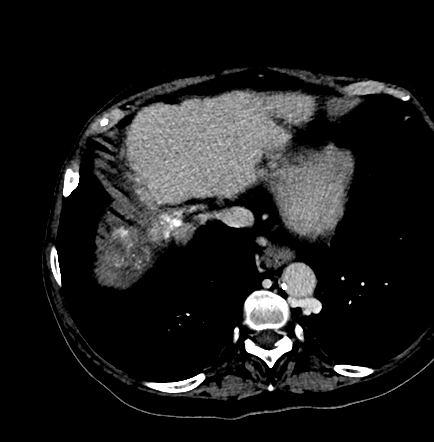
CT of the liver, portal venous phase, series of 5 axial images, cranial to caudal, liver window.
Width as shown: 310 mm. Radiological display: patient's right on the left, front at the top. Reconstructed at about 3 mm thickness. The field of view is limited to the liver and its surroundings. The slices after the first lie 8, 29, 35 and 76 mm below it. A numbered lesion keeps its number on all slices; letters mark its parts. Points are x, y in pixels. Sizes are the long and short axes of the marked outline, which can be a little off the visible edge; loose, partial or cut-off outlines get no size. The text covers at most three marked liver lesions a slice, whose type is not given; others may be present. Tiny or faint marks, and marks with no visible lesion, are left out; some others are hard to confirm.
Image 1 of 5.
(1) A hypoattenuating, poorly enhancing mass is seen in the right liver lobe. It is hypoattenuating to the liver parenchyma by about 40 HU (55 versus 95 HU). It lies at (130, 249).
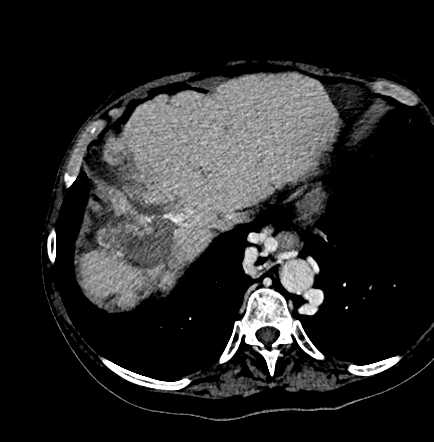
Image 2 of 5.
(1) There is an ovoid poorly enhancing, hypoattenuating mass in the right hepatic lobe, measuring about 5.4 x 3.1 cm. It is hypoattenuating to the liver parenchyma by about 30 HU (55 versus 85 HU).
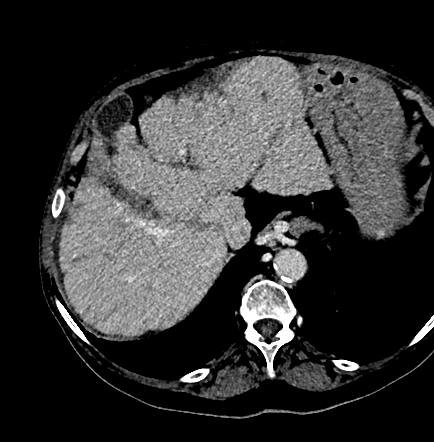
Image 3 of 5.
(2) This slice shows a hypoattenuating lesion in the left hepatic lobe, about 0.4 cm. It is too small to characterize. Position: (264, 95).
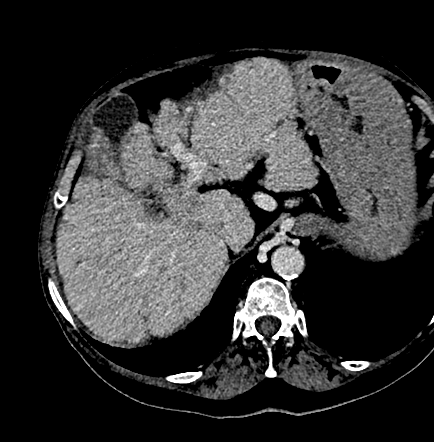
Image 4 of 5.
(3) A hypoattenuating lesion is seen in the right hepatic lobe; it measures about 0.3 cm on this slice. At this size it is too small to characterize. It lies at (145, 318).
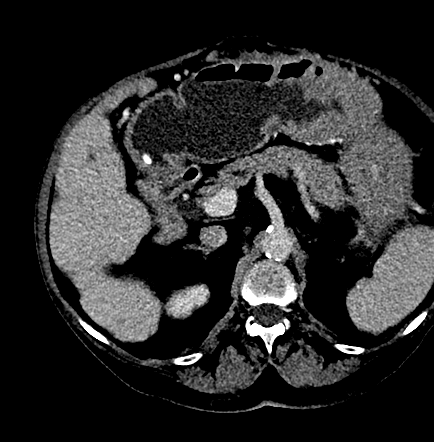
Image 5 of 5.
(4) This slice shows a hypoattenuating lesion in the right lobe, about 0.6 cm. It is too small to characterize. Location on the image: (91, 156).
Impression: Four marked liver lesions are seen on these slices in both lobes.